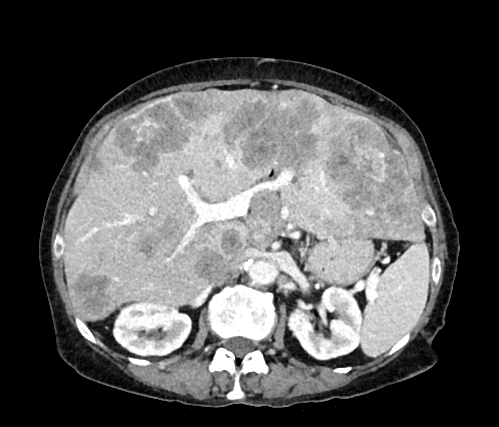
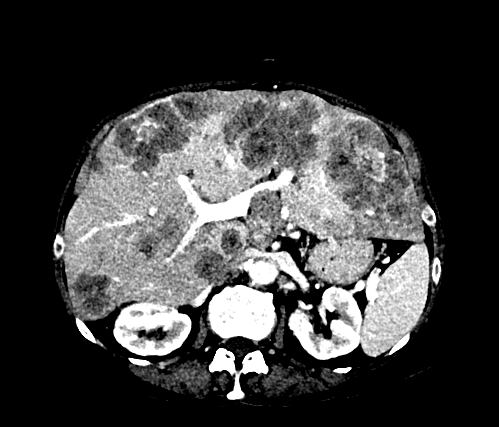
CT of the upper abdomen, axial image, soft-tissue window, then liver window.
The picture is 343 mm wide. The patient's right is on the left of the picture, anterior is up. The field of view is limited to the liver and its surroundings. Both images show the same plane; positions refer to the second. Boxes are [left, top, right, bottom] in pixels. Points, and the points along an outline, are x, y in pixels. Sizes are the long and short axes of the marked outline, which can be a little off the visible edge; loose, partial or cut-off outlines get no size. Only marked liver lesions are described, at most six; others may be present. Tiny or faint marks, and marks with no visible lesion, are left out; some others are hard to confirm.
Findings: This slice shows eight marked areas, which belong to two liver lesions. (1a) 84 by 51 mm hypoattenuating part in the left liver lobe, outline 357,121 365,121 375,125 381,131 388,144 404,160 409,178 406,194 410,204 410,211 413,215 410,226 383,233 369,228 368,222 372,218 371,214 368,211 351,209 343,201 327,174 325,161 329,141 339,128. (1b) Hypoattenuating part, 68 by 49 mm, in the left lobe, outline 289,95 294,100 305,98 317,107 319,115 311,128 317,138 316,156 296,170 275,165 266,169 248,167 242,160 239,146 226,142 225,124 231,114 246,102 267,100 291,104. (1c) Hypoattenuating part, 75 by 39 mm, in the liver, outline 182,94 207,96 214,102 216,109 193,130 180,148 163,153 151,170 146,172 135,169 133,167 133,161 122,154 115,146 115,128 120,123 134,117 150,106 159,102 170,101 176,96. (2) Hypoattenuating lesion, 32 by 26 mm, in the right hepatic lobe, toward the back, outline 83,273 102,275 107,277 109,280 108,289 111,296 111,304 107,310 100,315 93,316 86,314 82,311 78,304 72,289 72,284 76,278. (1d) Hypoattenuating part, mostly in the right hepatic lobe, at (170, 229). (1e) Hypoattenuating part in the liver, at (207, 263). Part 1a measures about 100 HU against about 130 HU in the liver around it. Its attenuation is heterogeneous, from about 75 to 140 HU.
Conclusion: Multiple liver lesions in both lobes, up to 8.4 cm here. All are hypoattenuating to the liver.